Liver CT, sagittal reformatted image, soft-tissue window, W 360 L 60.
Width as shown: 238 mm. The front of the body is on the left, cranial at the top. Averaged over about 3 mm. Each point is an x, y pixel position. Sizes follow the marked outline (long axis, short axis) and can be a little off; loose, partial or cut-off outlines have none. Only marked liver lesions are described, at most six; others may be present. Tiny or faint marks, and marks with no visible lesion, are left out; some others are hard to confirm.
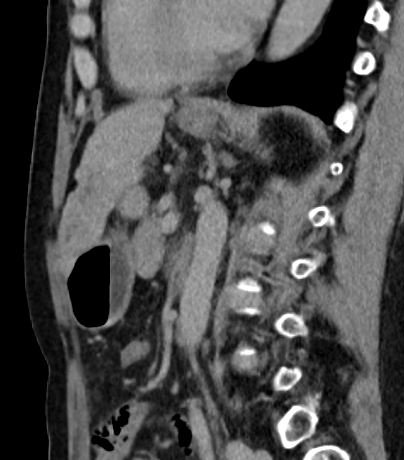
- Findings: There is a hypoattenuating lesion in the left lobe.
- Appearance: It is hypoattenuating to the liver parenchyma by about 25 HU (50 versus 75 HU).
- Position: (90, 185).
- Impression: Hypoattenuating lesion in the left lobe.